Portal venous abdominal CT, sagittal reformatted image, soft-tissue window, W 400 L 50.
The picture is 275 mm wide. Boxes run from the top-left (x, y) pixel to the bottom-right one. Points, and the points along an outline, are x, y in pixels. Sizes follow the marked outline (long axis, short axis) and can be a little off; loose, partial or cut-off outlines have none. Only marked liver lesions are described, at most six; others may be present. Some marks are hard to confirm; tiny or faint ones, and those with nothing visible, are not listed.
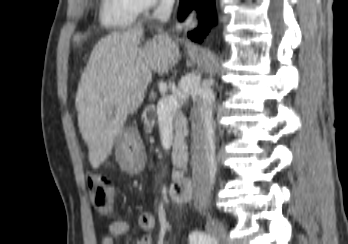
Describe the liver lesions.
A hypoattenuating lesion is seen in the left hepatic lobe; it measures about 12 by 9 mm on this plane.
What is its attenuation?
It is hypoattenuating to the liver parenchyma by about 20 HU (80 versus 100 HU).
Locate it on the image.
It lies within (106, 105) to (116, 119).